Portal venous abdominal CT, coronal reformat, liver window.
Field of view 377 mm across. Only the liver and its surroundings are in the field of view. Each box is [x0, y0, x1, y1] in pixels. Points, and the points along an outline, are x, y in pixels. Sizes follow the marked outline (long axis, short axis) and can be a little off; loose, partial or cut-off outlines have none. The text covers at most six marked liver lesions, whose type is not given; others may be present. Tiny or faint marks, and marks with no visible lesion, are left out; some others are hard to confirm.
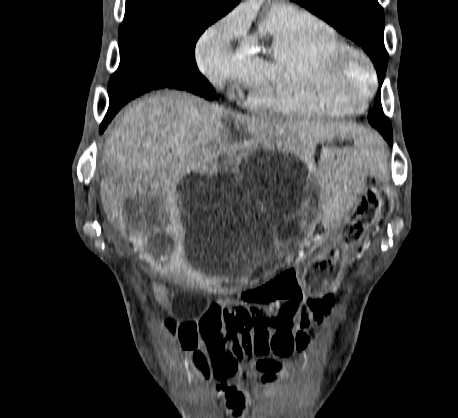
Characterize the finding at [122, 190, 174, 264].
Hypoattenuating, poorly enhancing mass mostly in the right hepatic lobe, about 65 by 40 mm. Its attenuation is about 55 HU; the adjacent liver is about 90 HU.
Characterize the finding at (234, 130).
Hypoattenuating, poorly enhancing mass in the left hepatic lobe. It measures about 55 HU against about 85 HU in the liver around it.
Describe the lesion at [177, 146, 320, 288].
Hypoattenuating mass mostly in the left hepatic lobe, about 127 by 111 mm. It is hypoattenuating to the liver parenchyma by about 60 HU (30 versus 90 HU).